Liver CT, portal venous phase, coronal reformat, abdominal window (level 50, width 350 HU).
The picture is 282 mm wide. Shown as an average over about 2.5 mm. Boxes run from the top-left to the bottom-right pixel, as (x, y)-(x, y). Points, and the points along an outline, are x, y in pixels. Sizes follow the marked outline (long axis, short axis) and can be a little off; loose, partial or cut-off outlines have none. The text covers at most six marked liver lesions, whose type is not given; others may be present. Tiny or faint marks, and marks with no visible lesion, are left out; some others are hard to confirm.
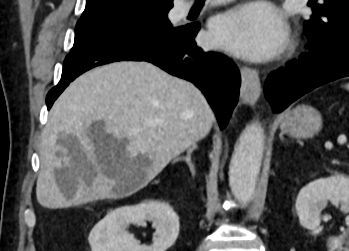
Large hypoattenuating mass in the right liver lobe, subcapsular. It is hypoattenuating to the liver parenchyma by about 60 HU (35 versus 95 HU). It is partially enhancing, ranging from about 20 to 85 HU. It lies at (96, 164).